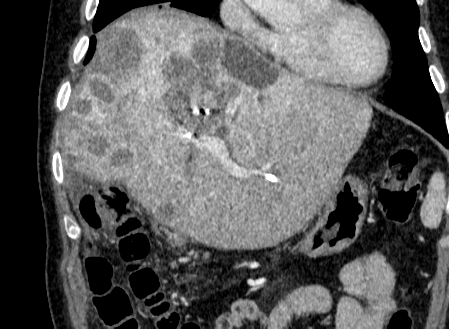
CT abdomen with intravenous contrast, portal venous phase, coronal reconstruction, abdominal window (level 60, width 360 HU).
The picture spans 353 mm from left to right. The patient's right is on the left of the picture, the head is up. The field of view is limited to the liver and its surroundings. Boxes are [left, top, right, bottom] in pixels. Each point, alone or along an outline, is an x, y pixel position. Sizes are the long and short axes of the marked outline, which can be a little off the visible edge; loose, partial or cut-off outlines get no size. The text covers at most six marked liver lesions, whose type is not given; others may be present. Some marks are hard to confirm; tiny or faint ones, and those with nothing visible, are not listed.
Findings: This plane shows at least seven marked areas, which belong to at least two liver lesions. (1a) Lobulated hypoattenuating part, 92 x 70 mm overall, in the liver, within [163, 37, 277, 130]. (1b) Hypoattenuating, poorly enhancing part, 62 x 35 mm, in the right liver lobe, abutting the liver capsule, within [89, 27, 142, 102]. (1c) Hypoattenuating, poorly enhancing part, 23 x 17 mm, in the right lobe, within [79, 132, 108, 156]. (1d) Lobulated hypoattenuating, poorly enhancing part, in the right hepatic lobe, at (82, 107). (1e) 18 x 16 mm rounded poorly enhancing, hypoattenuating part in the right hepatic lobe, within [110, 148, 132, 168]. (2) 16 x 15 mm hypoattenuating, poorly enhancing lesion in the liver, within [157, 203, 176, 221]. Part 1a's attenuation is about 55 HU; the adjacent liver is about 110 HU. It enhances only in part, measuring from about 10 to 110 HU. It could be a cluster of lesions or two adjacent lesions that have merged. It is well defined.
Impression: Multiple liver lesions, up to 9.2 cm here. All are hypoattenuating to the liver.